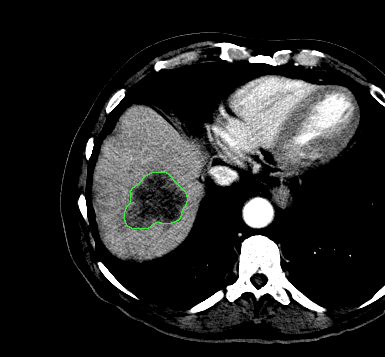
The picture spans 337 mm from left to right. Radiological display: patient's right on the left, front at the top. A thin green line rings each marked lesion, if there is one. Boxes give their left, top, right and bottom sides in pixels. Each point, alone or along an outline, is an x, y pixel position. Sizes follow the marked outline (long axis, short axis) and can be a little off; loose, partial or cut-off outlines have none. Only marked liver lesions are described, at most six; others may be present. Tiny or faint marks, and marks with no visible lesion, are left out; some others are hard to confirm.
CT of the upper abdomen, axial image, liver window, W 160 L 100.
Findings: This slice shows a hypoattenuating lesion in the right lobe, about 58 x 46 mm. It measures about 45 HU against about 105 HU in the liver around it.
IMPRESSION: Hypoattenuating lesion, 5.8 cm, in the right lobe.